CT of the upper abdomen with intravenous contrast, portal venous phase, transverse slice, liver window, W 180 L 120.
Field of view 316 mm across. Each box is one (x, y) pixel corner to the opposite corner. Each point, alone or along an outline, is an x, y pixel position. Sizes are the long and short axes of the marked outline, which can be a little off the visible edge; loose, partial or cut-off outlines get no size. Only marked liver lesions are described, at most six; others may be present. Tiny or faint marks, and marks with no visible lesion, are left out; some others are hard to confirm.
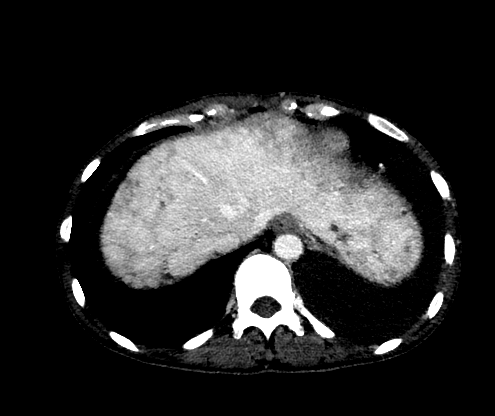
Description: This slice shows at least four marked liver lesions. (1) Hypoattenuating focal lesion, in the liver, at (341, 238). (2) Hypoattenuating lesion, 6 mm, in the liver, within (330, 224) to (338, 231). (3) 5 mm hypoattenuating focal lesion in the left liver lobe, within (405, 246) to (410, 252). (4) Hypoattenuating lesion, 4 mm, in the left lobe, within (401, 209) to (406, 214). Lesions 2, 3 and 4 are too small to characterize.
Impression: Multiple liver lesions. All are hypoattenuating to the liver.